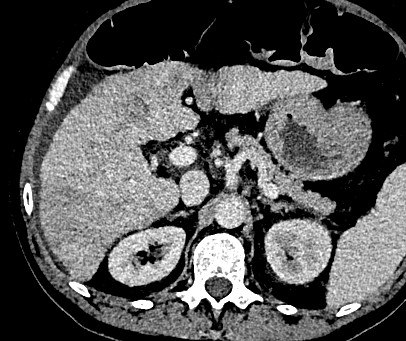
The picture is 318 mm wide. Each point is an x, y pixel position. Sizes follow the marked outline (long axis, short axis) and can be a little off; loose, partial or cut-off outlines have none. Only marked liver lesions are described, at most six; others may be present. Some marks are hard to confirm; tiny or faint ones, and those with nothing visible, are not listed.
Portal venous liver CT, axial image, narrow liver window (level 50, width 160 HU).
On this image: This slice shows at least two marked areas that join into one lesion outside it. (1a) Faintly hypoattenuating part, in the left lobe, subcapsular, at (204, 84). (1b) Slightly hypoattenuating part in the left lobe, at (178, 75). Part 1a measures about 50 HU against about 65 HU in the liver around it.